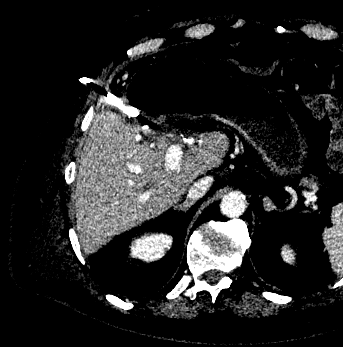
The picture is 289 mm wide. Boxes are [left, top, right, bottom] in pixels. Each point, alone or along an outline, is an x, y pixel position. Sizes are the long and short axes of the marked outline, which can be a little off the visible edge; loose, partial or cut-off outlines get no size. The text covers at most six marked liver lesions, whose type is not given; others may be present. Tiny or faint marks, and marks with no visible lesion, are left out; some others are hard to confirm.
CT of the liver, portal venous phase, axial slice, narrow liver window (level 90, width 150 HU).
No marked lesion here. The liver measures about 95 HU.